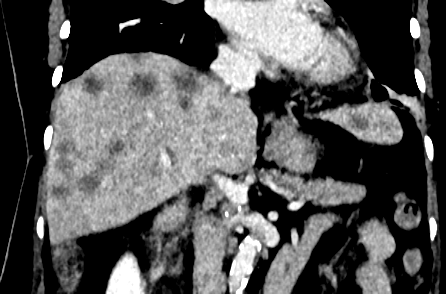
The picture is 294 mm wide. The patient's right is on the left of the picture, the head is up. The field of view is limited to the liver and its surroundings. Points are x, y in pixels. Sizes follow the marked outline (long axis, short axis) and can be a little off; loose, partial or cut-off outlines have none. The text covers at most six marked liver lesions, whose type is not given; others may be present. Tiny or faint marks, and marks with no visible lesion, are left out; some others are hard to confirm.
Portal venous liver CT, coronal reformatted image, liver window.
At least five marked liver lesions are seen on this plane. (1) Large hypoattenuating lesion, in the right liver lobe, at (87, 176). (2) Poorly enhancing, hypoattenuating lesion, 2.8 x 2.2 cm, in the liver, abutting the liver capsule, at (186, 83). (3) 2.2 x 1.8 cm hypoattenuating, poorly enhancing lesion in the right hepatic lobe, at (142, 85). (4) 1.6 x 1.4 cm hypoattenuating, poorly enhancing lesion in the right lobe, at (92, 83). (5) Poorly enhancing, hypoattenuating lesion, 1.3 x 1.1 cm, in the left hepatic lobe, at (358, 121). Lesion 1 measures about 70 HU against about 95 HU in the liver around it. It enhances unevenly, from about 45 to 105 HU. It may consist of adjoining lesions.